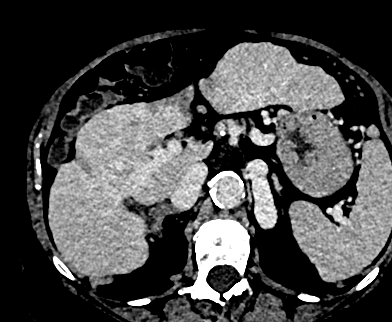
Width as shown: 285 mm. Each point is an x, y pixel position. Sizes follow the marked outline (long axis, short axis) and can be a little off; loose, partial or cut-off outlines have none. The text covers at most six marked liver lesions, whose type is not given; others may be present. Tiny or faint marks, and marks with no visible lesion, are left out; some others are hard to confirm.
Abdominal CT, axial slice, liver window, W 160 L 90.
Findings: There is a hypoattenuating lesion in the left lobe. It is larger on the slices above. Position: (209, 85).
Conclusion: Hypoattenuating lesion in the left lobe.